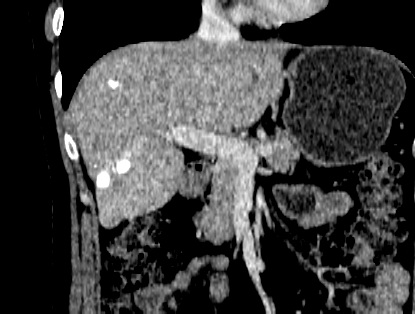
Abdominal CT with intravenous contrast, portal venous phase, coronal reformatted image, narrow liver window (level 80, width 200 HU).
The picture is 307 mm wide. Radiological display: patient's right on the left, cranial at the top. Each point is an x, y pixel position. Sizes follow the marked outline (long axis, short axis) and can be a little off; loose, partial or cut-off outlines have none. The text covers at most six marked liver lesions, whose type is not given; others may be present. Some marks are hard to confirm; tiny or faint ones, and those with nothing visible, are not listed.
This plane shows at least three marked liver lesions. (1) Hyperattenuating lesion, 1.1 x 0.9 cm, in the right hepatic lobe, at (122, 166). (2) Markedly hyperattenuating lesion in the right liver lobe, at (103, 179). (3) Markedly hyperattenuating focal lesion, in the right hepatic lobe, at (112, 83). This plane passes near its edge.